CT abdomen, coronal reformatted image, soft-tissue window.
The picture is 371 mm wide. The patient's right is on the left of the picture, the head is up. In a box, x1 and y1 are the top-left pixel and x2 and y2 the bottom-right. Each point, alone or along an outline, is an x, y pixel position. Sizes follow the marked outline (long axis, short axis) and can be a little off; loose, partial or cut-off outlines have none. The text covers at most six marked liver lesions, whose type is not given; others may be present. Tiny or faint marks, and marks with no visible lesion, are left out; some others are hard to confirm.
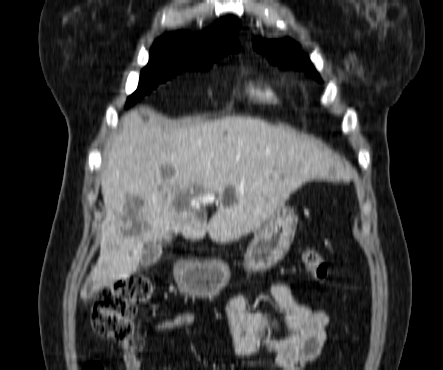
Findings: This plane shows at least eight marked areas, which belong to at least four liver lesions. (1a) Large hypoattenuating part, in the liver, at (184, 202). (1b) Hypoattenuating part, in the liver, at (130, 224). (1c) 2.0 x 1.4 cm hypoattenuating part in the left lobe, outline 227,185 231,185 231,187 234,188 236,202 234,202 233,205 229,205 228,208 225,208 225,206 222,205 221,197 224,188 226,188. (1d) Hypoattenuating part, in the right hepatic lobe, subcapsular, at (95, 284). (2) Hypoattenuating lesion in the liver, at (142, 111). (1e) Hypoattenuating part in the right lobe, at (110, 246).
Impression: Multiple liver lesions in both lobes. All are hypoattenuating to the liver.